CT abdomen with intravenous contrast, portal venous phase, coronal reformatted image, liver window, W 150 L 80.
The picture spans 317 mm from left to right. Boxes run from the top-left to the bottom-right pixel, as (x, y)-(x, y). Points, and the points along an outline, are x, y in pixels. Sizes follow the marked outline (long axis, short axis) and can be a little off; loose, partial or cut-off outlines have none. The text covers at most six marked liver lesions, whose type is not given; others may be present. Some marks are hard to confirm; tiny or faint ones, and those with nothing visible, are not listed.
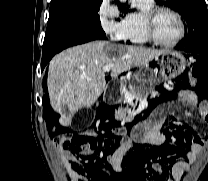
On this image: This plane shows two marked liver lesions. (1) Oval hypoattenuating lesion, 37 x 28 mm, in the left liver lobe, outline (110, 41) (115, 41) (119, 43) (123, 43) (123, 44) (126, 46) (126, 53) (122, 55) (121, 57) (119, 57) (118, 58) (111, 58) (110, 57) (107, 57) (107, 56) (105, 55) (103, 52) (103, 47) (105, 43) (109, 42). (2) 21 x 15 mm ovoid hypoattenuating lesion in the right lobe, outline (65, 104) (66, 104) (68, 106) (71, 112) (71, 115) (69, 116) (63, 115) (63, 114) (61, 112) (61, 108) (62, 107) (62, 105) (64, 105). Lesion 1 measures about 70 HU against about 95 HU in the liver around it.
Summary: Multiple liver lesions in both lobes, up to 3.7 cm here.